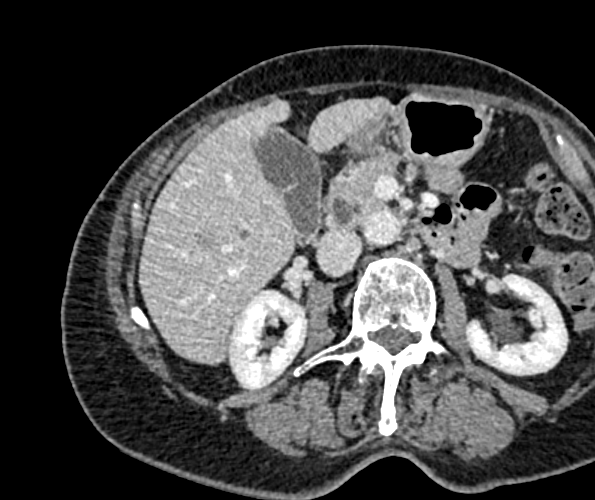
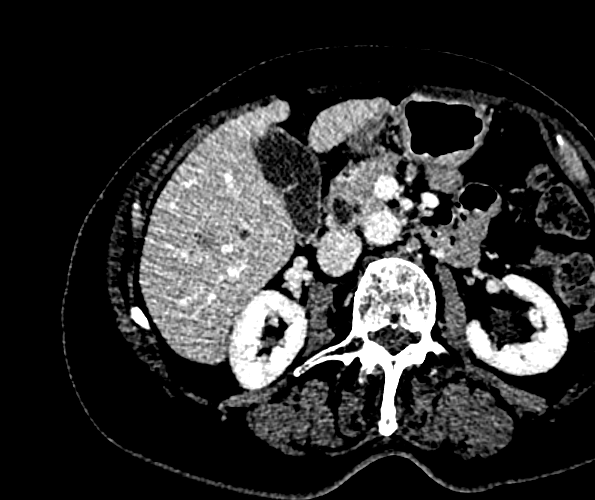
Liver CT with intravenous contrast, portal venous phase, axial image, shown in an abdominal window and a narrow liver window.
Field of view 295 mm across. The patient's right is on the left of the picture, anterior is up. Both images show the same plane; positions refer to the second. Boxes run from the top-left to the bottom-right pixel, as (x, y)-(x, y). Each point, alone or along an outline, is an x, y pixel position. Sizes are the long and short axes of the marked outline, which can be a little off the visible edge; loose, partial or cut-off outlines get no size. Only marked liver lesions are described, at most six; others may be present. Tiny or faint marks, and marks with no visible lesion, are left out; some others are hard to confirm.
Two focal liver lesions are marked on this slice. (1) 11 by 9 mm round hypoattenuating focal lesion in the right hepatic lobe, within (196, 232)-(215, 249). (2) 4 mm hypoattenuating lesion in the right liver lobe, within (241, 231)-(247, 236). Lesion 2 is too small to characterize. Lesion 1 measures about 90 HU against about 130 HU in the liver around it.